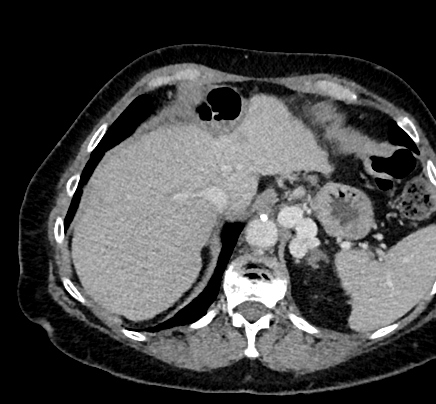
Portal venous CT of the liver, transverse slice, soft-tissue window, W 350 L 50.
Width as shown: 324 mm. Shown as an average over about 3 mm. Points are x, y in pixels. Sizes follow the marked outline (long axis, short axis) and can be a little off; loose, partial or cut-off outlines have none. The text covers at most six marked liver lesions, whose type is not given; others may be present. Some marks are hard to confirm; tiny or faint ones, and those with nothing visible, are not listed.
On this image: This slice shows a rounded hypoattenuating lesion in the left lobe, about 10 x 8 mm. It measures about 85 HU against about 110 HU in the liver around it. It lies at (242, 138).
IMPRESSION: Rounded hypoattenuating lesion in the left lobe, 1.0 cm on this slice.